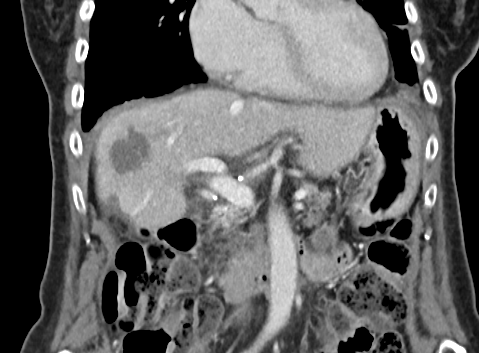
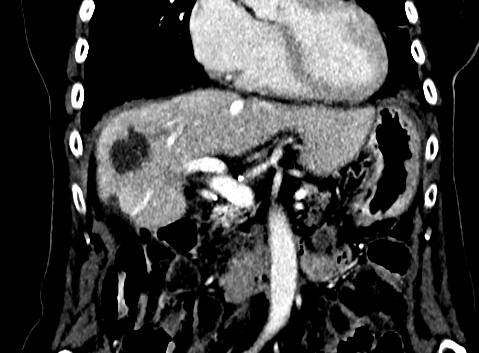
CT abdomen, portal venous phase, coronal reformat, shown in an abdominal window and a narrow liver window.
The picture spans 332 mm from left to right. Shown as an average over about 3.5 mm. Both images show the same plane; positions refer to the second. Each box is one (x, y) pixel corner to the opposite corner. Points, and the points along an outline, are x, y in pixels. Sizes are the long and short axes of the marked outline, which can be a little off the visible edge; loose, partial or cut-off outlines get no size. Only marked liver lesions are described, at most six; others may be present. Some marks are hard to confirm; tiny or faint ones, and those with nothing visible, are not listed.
{"findings": "Hypoattenuating lesion in the right lobe, about 34 by 28 mm.", "appearance": "It is hypoattenuating to the liver parenchyma by about 70 HU (40 versus 110 HU). Its margin is well defined.", "position": "Its outline runs through 130,127 138,133 143,134 146,138 150,147 150,156 148,161 145,162 141,168 136,169 135,171 126,172 125,174 118,174 115,171 111,161 110,150 114,141 127,135 128,128.", "impression": "Hypoattenuating lesion, 3.4 cm, in the right lobe."}